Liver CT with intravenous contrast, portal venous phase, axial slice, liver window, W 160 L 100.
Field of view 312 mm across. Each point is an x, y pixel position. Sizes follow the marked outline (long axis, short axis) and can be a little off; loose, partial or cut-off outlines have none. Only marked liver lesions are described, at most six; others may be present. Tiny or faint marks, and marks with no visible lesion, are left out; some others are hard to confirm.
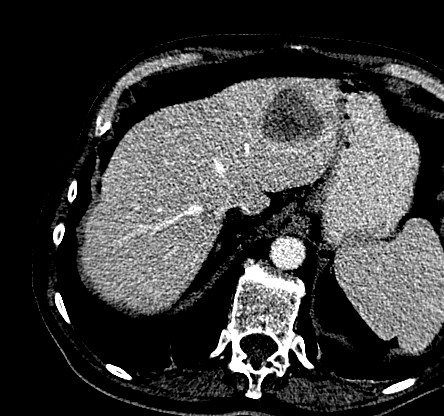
{"findings": "Round hypoattenuating lesion in the left lobe, about 44 by 38 mm.", "appearance": "It is hypoattenuating to the liver parenchyma by about 45 HU (70 versus 115 HU).", "impression": "Round hypoattenuating lesion in the left lobe, 4.4 cm on this slice."}